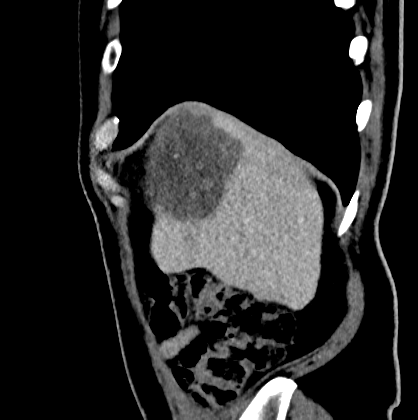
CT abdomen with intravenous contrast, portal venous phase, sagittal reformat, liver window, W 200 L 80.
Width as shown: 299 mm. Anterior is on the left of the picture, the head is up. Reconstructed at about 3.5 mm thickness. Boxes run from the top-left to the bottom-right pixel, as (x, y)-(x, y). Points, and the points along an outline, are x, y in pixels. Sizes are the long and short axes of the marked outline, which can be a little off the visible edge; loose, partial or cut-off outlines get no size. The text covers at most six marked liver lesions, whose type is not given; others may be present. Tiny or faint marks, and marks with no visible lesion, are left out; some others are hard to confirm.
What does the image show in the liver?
A poorly enhancing, hypoattenuating mass is seen in the right hepatic lobe, subcapsular; it measures about 86 by 66 mm on this plane.
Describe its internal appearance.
It is hypoattenuating to the liver parenchyma by about 50 HU (50 versus 100 HU).
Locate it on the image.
Its bounding box is (144, 102)-(243, 221).